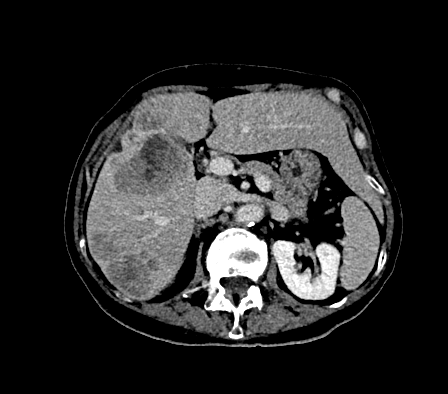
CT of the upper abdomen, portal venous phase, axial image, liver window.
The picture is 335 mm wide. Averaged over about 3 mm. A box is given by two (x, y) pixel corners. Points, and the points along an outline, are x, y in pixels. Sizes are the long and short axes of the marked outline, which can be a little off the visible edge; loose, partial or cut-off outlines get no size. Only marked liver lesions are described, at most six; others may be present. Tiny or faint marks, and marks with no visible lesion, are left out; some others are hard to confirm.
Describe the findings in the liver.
This slice shows two marked liver lesions. (1) Lobulated hypoattenuating lesion mainly in the right lobe, 64 x 53 mm overall, within (112, 110)-(189, 195). (2) Large lobulated slightly hypoattenuating mass in the right hepatic lobe, at (137, 273). It is larger on the slices above.
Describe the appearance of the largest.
Lesion 1 is hypoattenuating to the liver parenchyma by about 25 HU (65 versus 90 HU). Its outline is notched, as when neighboring lesions touch.